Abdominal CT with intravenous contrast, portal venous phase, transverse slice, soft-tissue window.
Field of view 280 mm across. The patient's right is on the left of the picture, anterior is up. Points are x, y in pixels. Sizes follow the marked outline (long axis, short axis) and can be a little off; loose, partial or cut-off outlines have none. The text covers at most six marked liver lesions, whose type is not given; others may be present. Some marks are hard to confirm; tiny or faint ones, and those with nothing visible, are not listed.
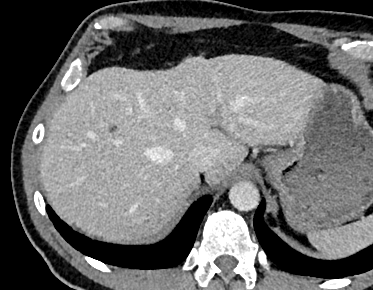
On this image: Hypoattenuating focal lesion in the right lobe, about 7 mm. It is too small to characterize. Location on the image: (113, 128).
Conclusion: Hypoattenuating focal lesion in the right lobe, 7 mm on this slice.